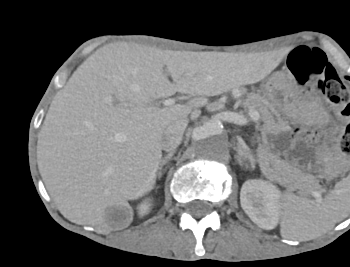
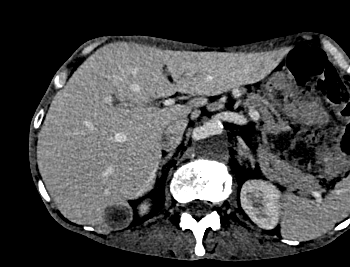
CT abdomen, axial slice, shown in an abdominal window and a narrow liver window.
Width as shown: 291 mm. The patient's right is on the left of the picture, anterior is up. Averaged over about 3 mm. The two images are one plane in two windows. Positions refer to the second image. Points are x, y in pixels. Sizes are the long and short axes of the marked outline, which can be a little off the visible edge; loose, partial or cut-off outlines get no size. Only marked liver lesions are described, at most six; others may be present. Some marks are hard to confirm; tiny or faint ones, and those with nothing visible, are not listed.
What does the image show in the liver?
Hypoattenuating lesion in the right lobe, posteriorly, about 22 by 21 mm.
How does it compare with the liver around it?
It is hypoattenuating to the liver parenchyma by about 45 HU (45 versus 90 HU).